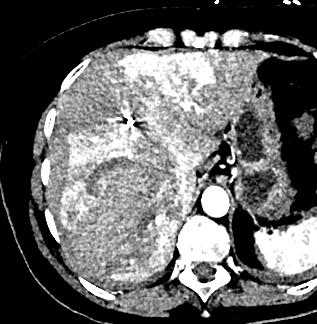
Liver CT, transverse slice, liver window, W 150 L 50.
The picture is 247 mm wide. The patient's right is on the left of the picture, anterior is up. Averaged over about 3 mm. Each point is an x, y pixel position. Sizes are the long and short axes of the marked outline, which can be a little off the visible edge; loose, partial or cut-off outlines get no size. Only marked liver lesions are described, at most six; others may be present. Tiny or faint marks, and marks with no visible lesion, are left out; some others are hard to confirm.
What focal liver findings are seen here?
This slice shows a large faintly hypoattenuating mass mostly in the right hepatic lobe.
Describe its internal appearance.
Its attenuation is about 70 HU; the adjacent liver is about 80 HU.
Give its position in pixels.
Location on the image: (114, 230).